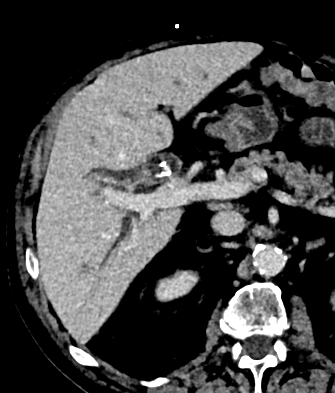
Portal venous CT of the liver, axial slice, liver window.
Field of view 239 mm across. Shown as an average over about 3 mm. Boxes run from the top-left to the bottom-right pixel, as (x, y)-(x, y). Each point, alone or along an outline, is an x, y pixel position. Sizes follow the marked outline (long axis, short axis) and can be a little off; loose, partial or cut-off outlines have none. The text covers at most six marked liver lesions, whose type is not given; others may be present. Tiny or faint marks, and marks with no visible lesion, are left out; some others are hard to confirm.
There is a hypoattenuating lesion in the right lobe, posteriorly. This slice passes near its upper end. It lies at (84, 267).